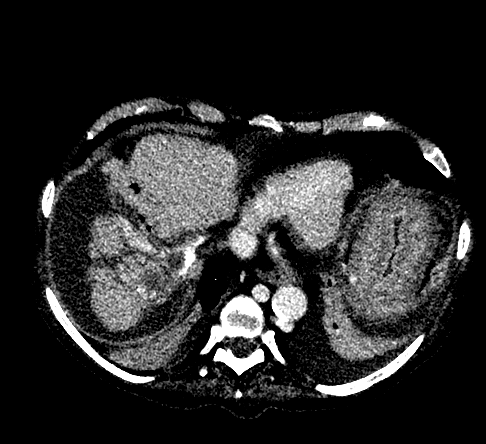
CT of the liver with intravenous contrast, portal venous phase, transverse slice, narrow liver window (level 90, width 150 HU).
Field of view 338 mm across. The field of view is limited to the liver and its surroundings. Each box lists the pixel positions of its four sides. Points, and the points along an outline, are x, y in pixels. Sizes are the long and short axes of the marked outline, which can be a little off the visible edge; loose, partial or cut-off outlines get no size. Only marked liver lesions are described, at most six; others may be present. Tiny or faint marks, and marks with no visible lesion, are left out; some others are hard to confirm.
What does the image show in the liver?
Slightly hypoattenuating mass in the right liver lobe.
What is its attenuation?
Its attenuation is about 80 HU; the adjacent liver is about 95 HU. It enhances unevenly, from about 45 to 120 HU.
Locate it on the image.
It lies at (150, 283).